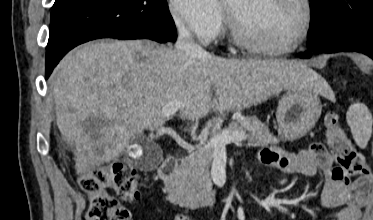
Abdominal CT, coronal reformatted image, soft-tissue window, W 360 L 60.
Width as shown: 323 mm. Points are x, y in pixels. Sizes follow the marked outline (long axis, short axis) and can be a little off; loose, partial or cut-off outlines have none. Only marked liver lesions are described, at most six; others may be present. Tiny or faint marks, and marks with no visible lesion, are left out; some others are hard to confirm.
Four focal liver lesions are marked on this plane. (1) Lobulated hypoattenuating lesion in the right liver lobe, at (98, 134). (2) Hypoattenuating lesion in the liver, at (144, 56). (3) Rounded hypoattenuating lesion, 12 x 10 mm, in the right liver lobe, at (127, 81). (4) Hypoattenuating focal lesion, 7 x 5 mm, in the right liver lobe, at (110, 86). Lesion 1 measures about 55 HU against about 80 HU in the liver around it. Its outline is notched, as when neighboring lesions touch.